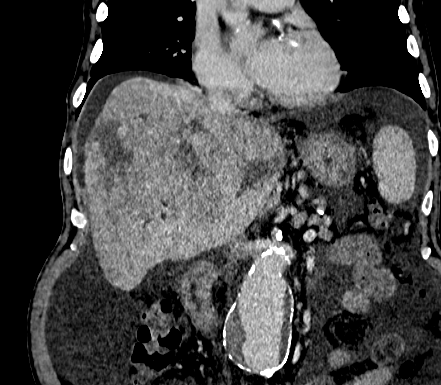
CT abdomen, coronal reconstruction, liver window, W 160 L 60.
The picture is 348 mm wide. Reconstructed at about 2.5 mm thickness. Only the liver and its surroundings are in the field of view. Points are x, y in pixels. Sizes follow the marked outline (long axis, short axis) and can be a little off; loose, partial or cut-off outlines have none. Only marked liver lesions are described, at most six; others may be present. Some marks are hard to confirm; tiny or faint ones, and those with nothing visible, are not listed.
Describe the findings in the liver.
This plane shows three marked areas, which belong to two liver lesions. (1) Large faintly hypoattenuating mass lesion in the right hepatic lobe, at (126, 203). (2a) Large part mainly in the left lobe, at (255, 172). (2b) Faintly hypoattenuating part in the liver, at (197, 154).
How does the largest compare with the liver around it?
Lesion 1 measures about 50 HU against about 65 HU in the liver around it.